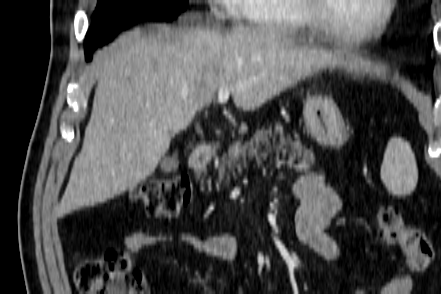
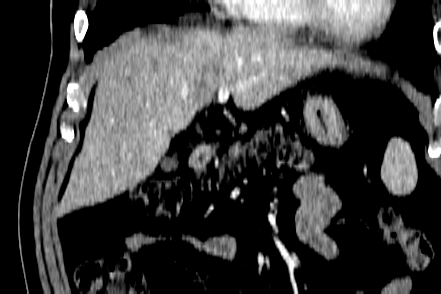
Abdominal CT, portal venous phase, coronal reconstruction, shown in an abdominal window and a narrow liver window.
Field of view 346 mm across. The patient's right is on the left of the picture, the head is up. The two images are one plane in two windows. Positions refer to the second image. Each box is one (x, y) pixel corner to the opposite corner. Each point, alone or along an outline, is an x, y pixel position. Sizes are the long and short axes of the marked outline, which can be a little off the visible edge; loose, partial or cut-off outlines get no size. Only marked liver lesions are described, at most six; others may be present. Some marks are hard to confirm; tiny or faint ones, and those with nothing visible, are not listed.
This plane shows a hypoattenuating mass lesion mainly in the left lobe. Its attenuation is about 70 HU; the adjacent liver is about 90 HU. Position: (203, 85).